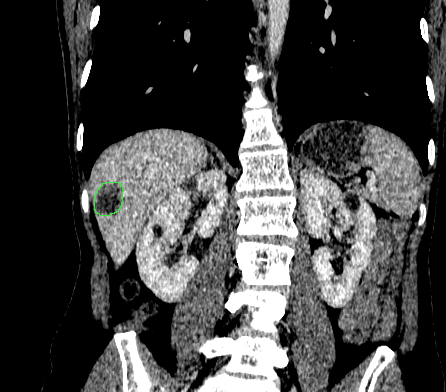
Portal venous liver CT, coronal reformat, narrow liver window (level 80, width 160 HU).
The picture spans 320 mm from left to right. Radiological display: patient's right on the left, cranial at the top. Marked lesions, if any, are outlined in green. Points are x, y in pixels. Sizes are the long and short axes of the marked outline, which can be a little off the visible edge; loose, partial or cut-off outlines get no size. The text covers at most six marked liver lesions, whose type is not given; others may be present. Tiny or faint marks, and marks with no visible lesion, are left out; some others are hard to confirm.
On this image: Hypoattenuating lesion in the right lobe, about 26 by 19 mm. It measures about 35 HU against about 95 HU in the liver around it. Its margin is well defined.
Summary: Hypoattenuating lesion in the right lobe, up to 2.6 cm here.